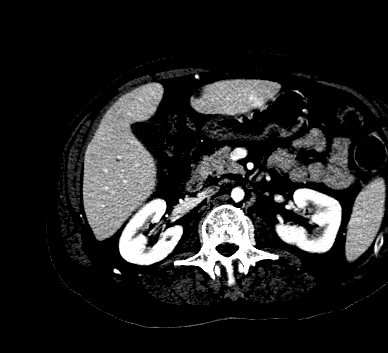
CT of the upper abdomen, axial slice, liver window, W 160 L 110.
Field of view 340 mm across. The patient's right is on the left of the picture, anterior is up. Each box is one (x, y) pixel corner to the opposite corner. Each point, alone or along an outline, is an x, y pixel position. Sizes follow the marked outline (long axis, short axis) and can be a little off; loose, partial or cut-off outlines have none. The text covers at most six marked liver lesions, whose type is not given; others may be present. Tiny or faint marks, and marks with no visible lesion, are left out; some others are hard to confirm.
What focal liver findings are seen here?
There is a hypoattenuating lesion in the left lobe, subcapsular. This slice passes near its lower end.
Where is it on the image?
Position: (198, 93).